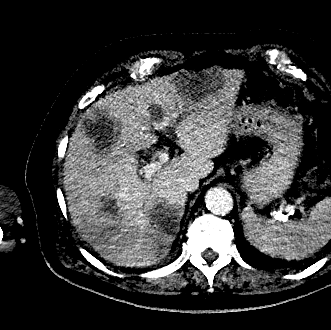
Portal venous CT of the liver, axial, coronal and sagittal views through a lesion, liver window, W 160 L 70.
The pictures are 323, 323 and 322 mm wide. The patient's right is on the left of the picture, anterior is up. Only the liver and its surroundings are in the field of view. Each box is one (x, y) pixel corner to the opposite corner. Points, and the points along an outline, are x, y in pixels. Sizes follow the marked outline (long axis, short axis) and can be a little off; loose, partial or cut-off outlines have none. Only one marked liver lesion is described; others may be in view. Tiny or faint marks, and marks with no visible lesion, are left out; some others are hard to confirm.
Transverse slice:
A round hypoattenuating lesion is seen in the right hepatic lobe; it measures about 46 by 39 mm on this slice. It measures about 30 HU against about 80 HU in the liver around it. Its outline runs through 95,108 99,108 107,111 113,117 118,120 121,124 120,136 118,140 112,147 110,152 104,154 96,153 93,151 91,146 91,142 82,130 81,126 82,121.
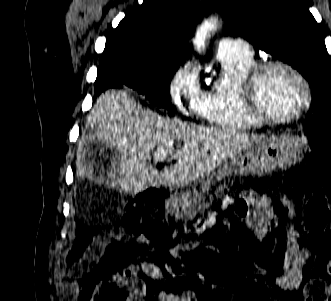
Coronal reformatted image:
58 by 38 mm. Outline: 87,127 96,127 97,137 105,139 106,141 110,141 116,147 118,147 121,154 121,159 119,162 120,173 118,177 110,179 109,181 101,181 87,171 81,159 83,143 86,138 85,131.
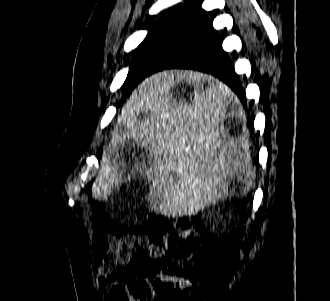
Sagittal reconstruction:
Position: (131, 156).
Summary: Round hypoattenuating lesion in the right hepatic lobe.